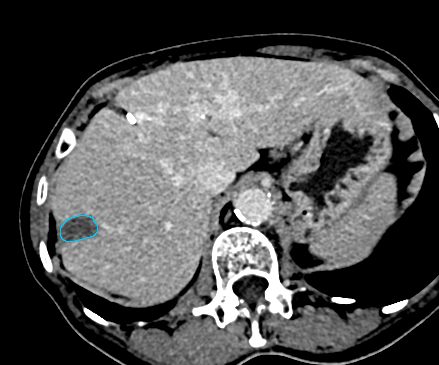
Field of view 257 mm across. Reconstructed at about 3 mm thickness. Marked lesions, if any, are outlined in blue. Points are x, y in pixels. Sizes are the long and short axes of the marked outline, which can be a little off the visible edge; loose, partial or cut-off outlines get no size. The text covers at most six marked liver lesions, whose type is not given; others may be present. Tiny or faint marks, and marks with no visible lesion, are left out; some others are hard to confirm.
CT of the upper abdomen, axial image, narrow liver window (level 90, width 180 HU).
{"findings": "An oval hypoattenuating lesion is seen in the right lobe; it measures about 22 by 13 mm on this slice.", "appearance": "It is hypoattenuating to the liver parenchyma by about 50 HU (55 versus 105 HU).", "impression": "Oval hypoattenuating lesion in the right lobe, 2.2 cm on this slice."}